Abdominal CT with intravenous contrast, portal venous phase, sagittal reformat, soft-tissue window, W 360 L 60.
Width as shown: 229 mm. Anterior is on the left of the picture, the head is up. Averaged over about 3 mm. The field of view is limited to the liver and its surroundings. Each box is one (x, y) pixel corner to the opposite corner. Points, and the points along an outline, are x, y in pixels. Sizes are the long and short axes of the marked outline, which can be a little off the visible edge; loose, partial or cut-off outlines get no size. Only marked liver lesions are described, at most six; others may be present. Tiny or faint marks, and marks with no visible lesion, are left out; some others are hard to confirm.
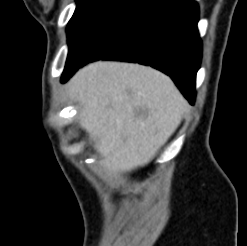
{"findings": "At least two marked liver lesions are seen on this plane. (1) 1.7 x 1.6 cm round hypoattenuating focal lesion in the right hepatic lobe, outline 140,105 145,105 149,109 148,116 144,120 137,120 133,116 133,108 135,106. (2) Oval hypoattenuating lesion, 1.2 x 0.8 cm, in the right lobe, outline 127,87 131,87 134,92 132,98 129,97 125,91.", "appearance": "Lesion 1 is hypoattenuating to the liver parenchyma by about 40 HU (70 versus 110 HU).", "impression": "Multiple liver lesions in the right lobe, up to 1.7 cm here."}